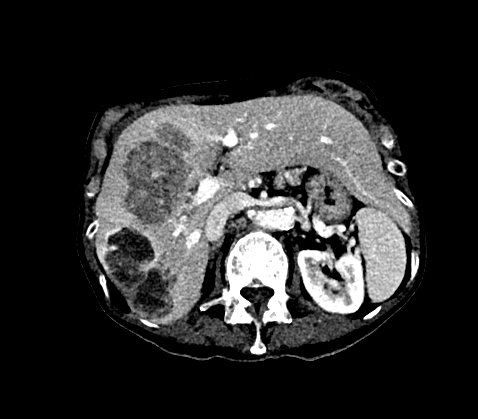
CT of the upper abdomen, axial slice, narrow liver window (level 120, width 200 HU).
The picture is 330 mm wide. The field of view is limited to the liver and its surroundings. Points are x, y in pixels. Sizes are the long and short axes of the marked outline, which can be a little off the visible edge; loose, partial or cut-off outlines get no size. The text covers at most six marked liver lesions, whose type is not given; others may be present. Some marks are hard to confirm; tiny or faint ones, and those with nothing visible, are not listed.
Two focal liver lesions are marked on this slice. (1) Hypoattenuating lesion, 7.2 x 4.4 cm, mainly in the right lobe, at (156, 171). (2) Hypoattenuating lesion, 6.7 x 3.6 cm, in the right liver lobe, abutting the liver capsule, at (129, 255). Lesion 1 measures about 100 HU against about 145 HU in the liver around it.